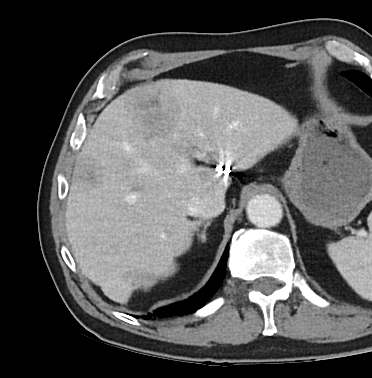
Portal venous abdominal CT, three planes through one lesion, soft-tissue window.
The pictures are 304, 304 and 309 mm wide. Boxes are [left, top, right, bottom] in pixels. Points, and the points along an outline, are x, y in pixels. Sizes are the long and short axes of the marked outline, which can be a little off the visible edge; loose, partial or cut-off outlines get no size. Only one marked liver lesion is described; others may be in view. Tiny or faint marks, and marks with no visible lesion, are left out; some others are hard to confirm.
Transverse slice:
This slice shows a round hypoattenuating lesion in the right liver lobe, about 28 x 25 mm. Its attenuation is about 85 HU; the adjacent liver is about 115 HU. Its bounding box is [74, 157, 103, 188].
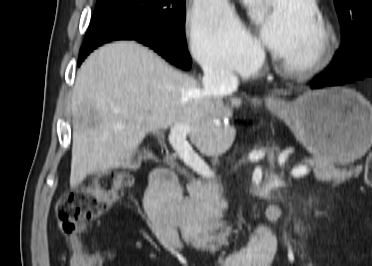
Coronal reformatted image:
28 x 25 mm. Location on the image: [74, 101, 103, 131].
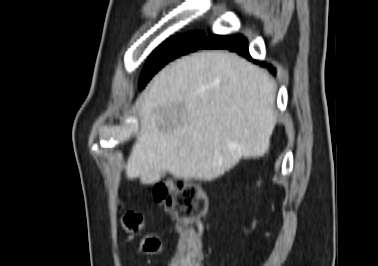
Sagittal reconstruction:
32 x 27 mm. Location on the image: [156, 101, 188, 134].
IMPRESSION: The lesion has a longest axial diameter of 29 mm over all slices, spans 28 mm from top to bottom and holds about 9.6 mL.